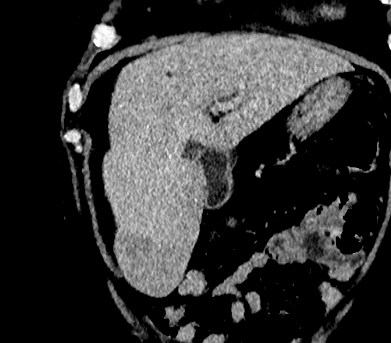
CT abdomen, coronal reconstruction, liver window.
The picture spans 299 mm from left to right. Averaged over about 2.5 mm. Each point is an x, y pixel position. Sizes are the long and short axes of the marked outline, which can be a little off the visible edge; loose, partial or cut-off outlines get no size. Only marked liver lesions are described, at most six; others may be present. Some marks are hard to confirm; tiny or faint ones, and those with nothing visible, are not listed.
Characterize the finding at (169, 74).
Hypoattenuating focal lesion in the left hepatic lobe, about 0.4 cm. At this size it is too small to characterize.
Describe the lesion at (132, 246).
Faintly hypoattenuating mass lesion in the liver. It is hypoattenuating to the liver parenchyma by about 10 HU (55 versus 65 HU).